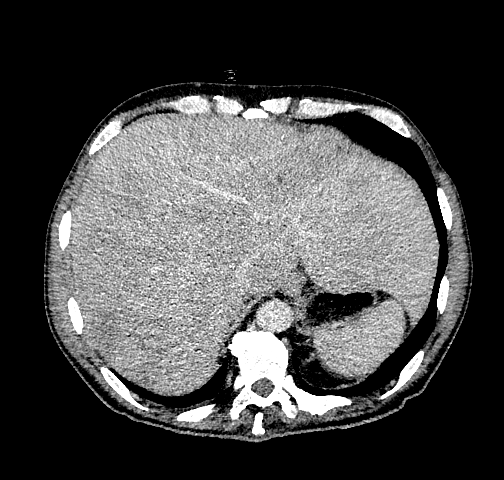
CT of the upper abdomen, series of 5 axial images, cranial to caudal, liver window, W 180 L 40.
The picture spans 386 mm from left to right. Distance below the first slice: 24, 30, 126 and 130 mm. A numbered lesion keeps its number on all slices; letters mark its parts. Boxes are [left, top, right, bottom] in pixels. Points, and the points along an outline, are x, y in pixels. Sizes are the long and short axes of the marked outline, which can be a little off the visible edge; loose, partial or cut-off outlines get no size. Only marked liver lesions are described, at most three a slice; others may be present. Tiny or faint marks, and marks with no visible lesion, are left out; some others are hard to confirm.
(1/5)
There are at least four marked areas on this slice; they are parts of at least three liver lesions. (1) Large mildly hypoattenuating mass in the left lobe, at (263, 192). (2) 38 x 26 mm faintly hypoattenuating lesion in the right liver lobe, toward the back, within [90, 304, 124, 349]. (3a) Faintly hypoattenuating part in the left liver lobe, at (358, 214). It is larger on the slices below. Lesion 1's attenuation is about 65 HU; the adjacent liver is about 75 HU.
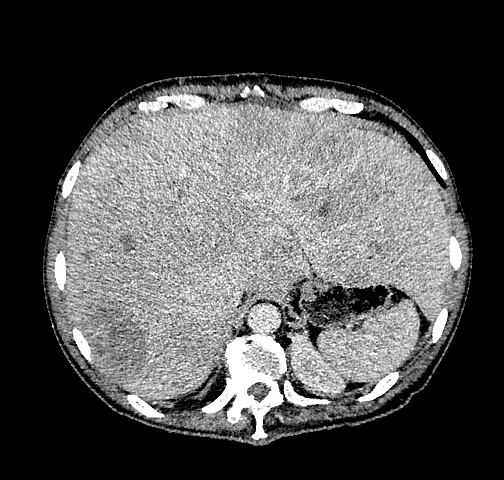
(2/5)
At least six marked liver lesions are seen on this slice. (2) Oval faintly hypoattenuating mass, 58 x 40 mm, in the right liver lobe, posteriorly, within [83, 299, 146, 368]. (3) Large mildly hypoattenuating lesion in the left liver lobe, at (329, 207). (4) Faintly hypoattenuating lesion in the left lobe, at (320, 154). It is larger on the slices below. Lesion 2's attenuation is about 45 HU; the adjacent liver is about 60 HU.
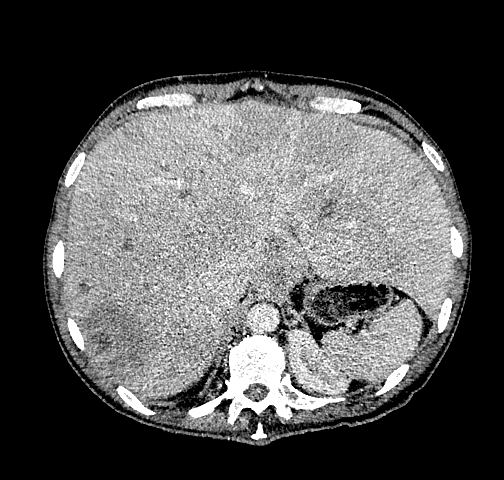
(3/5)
This slice shows at least seven marked areas, which belong to at least six liver lesions. (2) Hypoattenuating lesion, 57 x 43 mm, in the right hepatic lobe, posteriorly, within [81, 300, 151, 368]. (3a) Large lobulated slightly hypoattenuating part, in the left liver lobe, at (330, 206). (5) Slightly hypoattenuating lesion in the liver, at (278, 268). Lesion 2's attenuation is about 40 HU; the adjacent liver is about 60 HU.
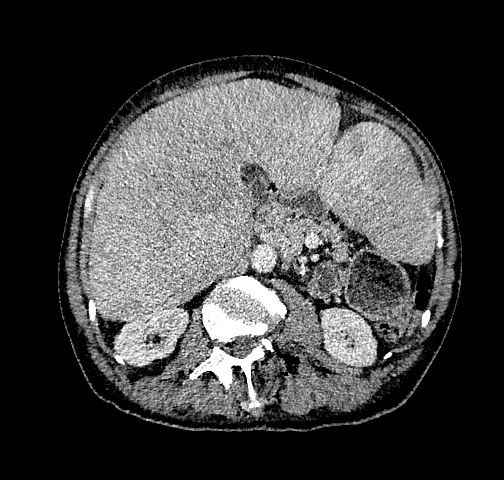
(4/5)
(6) There is a mildly hypoattenuating lesion in the left liver lobe. Its attenuation is about 60 HU; the adjacent liver is about 75 HU. Position: (357, 144).
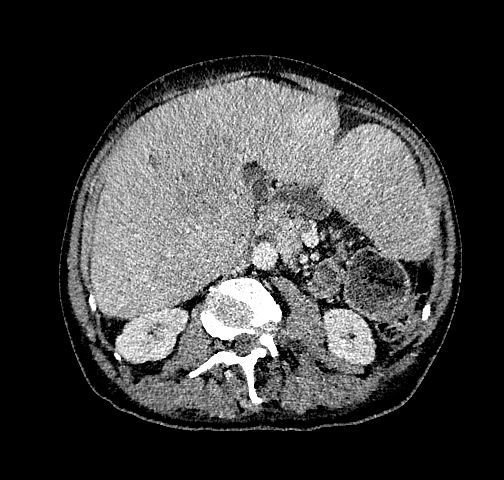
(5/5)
(7) A hypoattenuating lesion is seen in the liver. It lies at (155, 165).
Conclusion: The scan holds more than 15 marked liver lesions in both lobes.